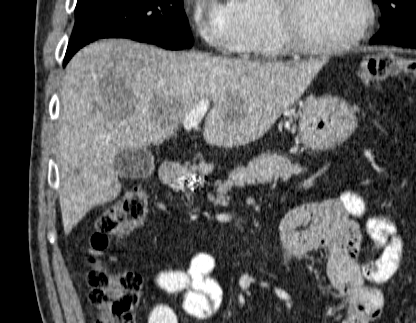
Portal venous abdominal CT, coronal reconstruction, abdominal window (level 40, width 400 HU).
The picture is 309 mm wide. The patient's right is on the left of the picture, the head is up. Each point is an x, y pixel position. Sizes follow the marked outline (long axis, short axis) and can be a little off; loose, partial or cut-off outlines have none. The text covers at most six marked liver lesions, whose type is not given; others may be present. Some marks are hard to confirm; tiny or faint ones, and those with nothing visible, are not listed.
This plane shows at least four marked areas, which belong to at least two liver lesions. (1a) Large hypoattenuating part in the right lobe, at (113, 97). (1b) 28 x 27 mm rounded poorly enhancing, hypoattenuating part in the liver, at (164, 109). (2) Rounded hypoattenuating, poorly enhancing lesion, 25 x 21 mm, in the left hepatic lobe, at (233, 111). (1c) 8 x 6 mm hypoattenuating part in the right liver lobe, at (77, 171). Part 1a's attenuation is about 55 HU; the adjacent liver is about 85 HU. It enhances only in part, measuring from about 25 to 90 HU. Its outline is notched, as when neighboring lesions touch.